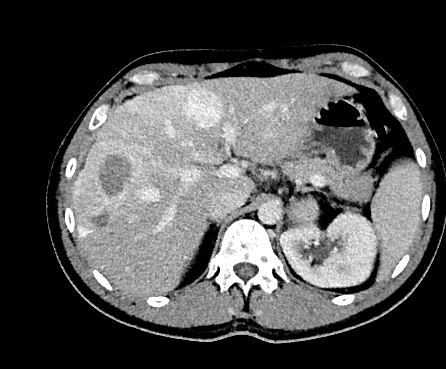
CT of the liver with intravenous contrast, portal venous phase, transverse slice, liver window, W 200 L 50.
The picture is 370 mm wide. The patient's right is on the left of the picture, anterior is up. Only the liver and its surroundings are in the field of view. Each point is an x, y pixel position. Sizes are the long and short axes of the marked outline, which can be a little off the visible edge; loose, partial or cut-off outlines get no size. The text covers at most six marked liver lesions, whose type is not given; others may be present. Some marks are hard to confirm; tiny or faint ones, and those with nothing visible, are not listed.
{"findings": "There are four marked areas on this slice; they are parts of two liver lesions. (1a) Hypoattenuating, poorly enhancing part, in the right hepatic lobe, at (115, 173). This slice passes near its lower end. (2a) Hyperattenuating part mostly in the left hepatic lobe, at (208, 111). (2b) Slightly hypoattenuating part, in the liver, at (212, 140). (1b) Oval hypoattenuating, poorly enhancing part in the right hepatic lobe, at (101, 220). It is larger on the slices above.", "appearance": "Part 1a is hypoattenuating to the liver parenchyma by about 40 HU (55 versus 95 HU).", "impression": "Multiple liver lesions in both lobes."}